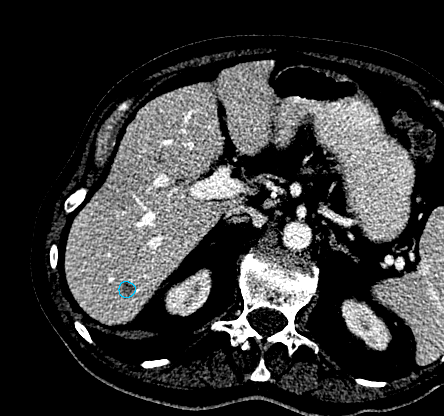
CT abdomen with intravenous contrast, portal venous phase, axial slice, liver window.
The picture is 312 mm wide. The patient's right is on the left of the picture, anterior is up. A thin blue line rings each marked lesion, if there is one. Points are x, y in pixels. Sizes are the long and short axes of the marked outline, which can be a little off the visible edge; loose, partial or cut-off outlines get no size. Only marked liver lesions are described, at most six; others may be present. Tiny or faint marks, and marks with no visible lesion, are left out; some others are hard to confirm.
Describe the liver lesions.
There is a rounded hypoattenuating focal lesion in the right liver lobe, measuring about 11 x 10 mm.
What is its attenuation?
Its attenuation is about 70 HU; the adjacent liver is about 115 HU.